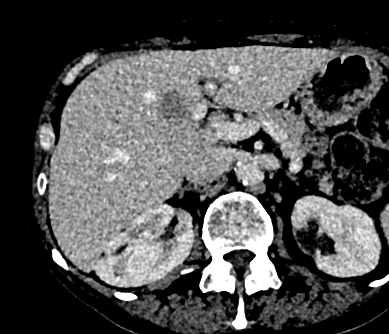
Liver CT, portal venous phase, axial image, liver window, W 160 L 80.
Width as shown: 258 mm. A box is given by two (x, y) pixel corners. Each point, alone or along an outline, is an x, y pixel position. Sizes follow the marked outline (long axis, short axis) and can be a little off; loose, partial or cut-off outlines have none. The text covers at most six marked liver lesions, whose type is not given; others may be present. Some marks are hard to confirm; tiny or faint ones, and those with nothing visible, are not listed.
Findings: Hypoattenuating focal lesion in the liver, about 22 by 21 mm. It measures about 70 HU against about 95 HU in the liver around it. It lies within (158, 91)-(189, 121).
Summary: Hypoattenuating focal lesion in the liver, up to 2.2 cm here.